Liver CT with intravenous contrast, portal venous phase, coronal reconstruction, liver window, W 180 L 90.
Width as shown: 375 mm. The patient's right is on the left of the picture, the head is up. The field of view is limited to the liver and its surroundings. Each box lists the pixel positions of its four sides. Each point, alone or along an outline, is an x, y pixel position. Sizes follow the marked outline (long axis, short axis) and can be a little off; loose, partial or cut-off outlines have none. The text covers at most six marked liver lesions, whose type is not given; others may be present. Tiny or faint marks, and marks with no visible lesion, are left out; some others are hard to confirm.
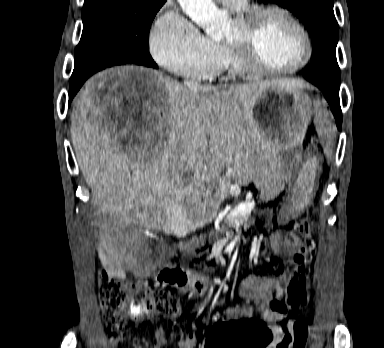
On this image: This plane shows at least three marked liver lesions. (1) 10.4 x 8.2 cm hypoattenuating mass lesion mainly in the right lobe, abutting the liver capsule, outline (105, 68) (142, 68) (143, 70) (152, 70) (158, 74) (165, 84) (168, 92) (171, 126) (163, 151) (148, 165) (128, 159) (109, 135) (106, 132) (98, 130) (88, 116) (88, 104) (94, 103) (91, 97) (91, 88) (94, 84) (97, 84) (103, 79). (2) Lobulated hypoattenuating mass lesion, 8.6 x 4.3 cm overall, in the left hepatic lobe, outline (266, 88) (282, 88) (290, 92) (300, 115) (302, 126) (291, 141) (292, 145) (299, 145) (301, 147) (300, 163) (296, 171) (286, 171) (283, 169) (278, 154) (284, 149) (285, 145) (277, 140) (267, 138) (259, 130) (253, 116) (253, 106) (257, 98). (3) Oval hypoattenuating lesion in the liver, at (187, 175). This plane passes near its edge. Lesion 1 measures about 70 HU against about 100 HU in the liver around it.
Conclusion: Multiple liver lesions in both lobes, up to 10.4 cm here. All are hypoattenuating to the liver.